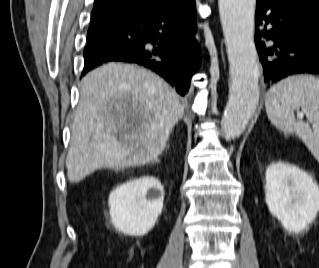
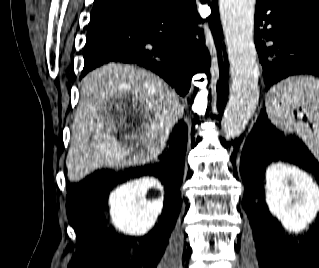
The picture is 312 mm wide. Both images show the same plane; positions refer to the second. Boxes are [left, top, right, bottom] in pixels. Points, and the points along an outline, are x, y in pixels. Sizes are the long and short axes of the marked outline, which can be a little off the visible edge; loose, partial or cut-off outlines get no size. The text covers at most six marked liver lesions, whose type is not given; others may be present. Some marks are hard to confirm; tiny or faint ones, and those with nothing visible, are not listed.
CT of the liver with intravenous contrast, portal venous phase, coronal reconstruction, shown in an abdominal window and a narrow liver window.
Description: There is a large hypoattenuating mass in the right hepatic lobe. Its attenuation is about 70 HU; the adjacent liver is about 100 HU. It is partially enhancing, ranging from about 35 to 105 HU. It lies at (127, 116).
Summary: Large hypoattenuating mass in the right hepatic lobe on this plane.